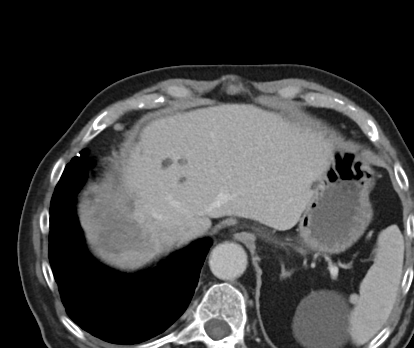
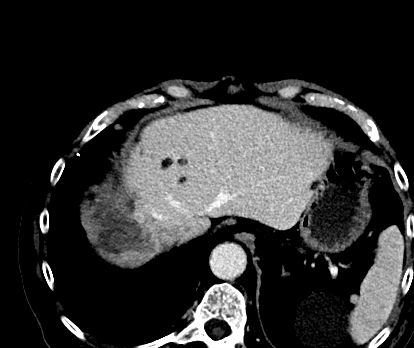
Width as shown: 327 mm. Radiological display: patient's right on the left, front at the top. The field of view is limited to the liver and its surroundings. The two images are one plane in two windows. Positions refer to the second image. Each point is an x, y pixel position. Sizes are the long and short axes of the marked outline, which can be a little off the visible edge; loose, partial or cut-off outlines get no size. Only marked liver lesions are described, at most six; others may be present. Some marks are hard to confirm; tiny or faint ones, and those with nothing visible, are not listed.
CT of the upper abdomen with intravenous contrast, portal venous phase, transverse slice, soft-tissue window, then liver window.
Six marked liver lesions are seen on this slice. (1) 56 by 44 mm poorly enhancing, hypoattenuating lesion in the liver, at (111, 212). (2) 10 by 7 mm hypoattenuating lesion in the liver, at (167, 162). (3) 8 by 6 mm hypoattenuating lesion in the liver, at (314, 185). (4) 7 by 5 mm hypoattenuating lesion in the liver, at (183, 179). (5) 6 mm hypoattenuating lesion in the liver, at (181, 161). (6) Hypoattenuating focal lesion, 3 mm, in the liver, at (141, 152). At this size, lesions 3, 4, 5 and 6 are too small to characterize. Lesion 1 measures about 50 HU against about 85 HU in the liver around it.